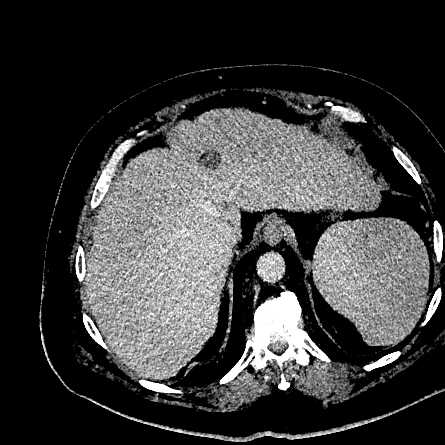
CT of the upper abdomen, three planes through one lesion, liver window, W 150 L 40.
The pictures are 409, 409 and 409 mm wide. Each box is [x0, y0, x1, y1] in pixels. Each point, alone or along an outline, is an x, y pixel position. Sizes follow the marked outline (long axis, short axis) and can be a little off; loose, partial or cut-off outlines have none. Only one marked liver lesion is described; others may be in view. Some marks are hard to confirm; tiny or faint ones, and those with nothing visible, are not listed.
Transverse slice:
There is a round lesion in the liver, measuring about 21 x 20 mm. Position: [199, 149, 220, 169].
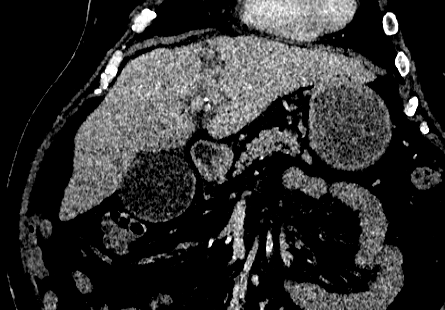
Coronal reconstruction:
Location on the image: (210, 58).
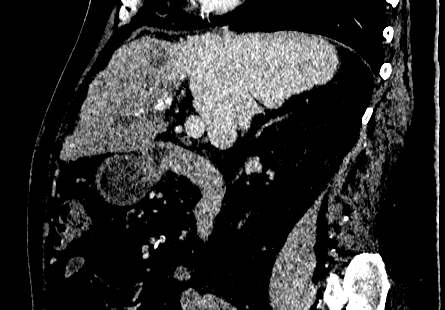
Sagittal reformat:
25 x 19 mm. Its bounding box is [149, 43, 169, 69].
Impression: Round lesion in the liver.